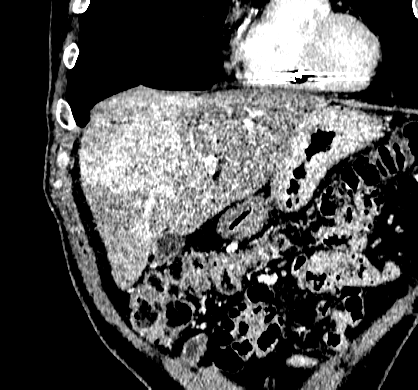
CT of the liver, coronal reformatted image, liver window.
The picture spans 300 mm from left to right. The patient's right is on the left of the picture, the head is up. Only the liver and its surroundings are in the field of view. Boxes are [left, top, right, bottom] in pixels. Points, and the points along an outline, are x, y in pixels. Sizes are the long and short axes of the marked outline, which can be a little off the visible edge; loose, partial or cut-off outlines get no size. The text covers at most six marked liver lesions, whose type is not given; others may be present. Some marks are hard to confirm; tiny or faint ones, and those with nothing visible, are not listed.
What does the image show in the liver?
A heterogeneous lesion is seen in the right lobe.
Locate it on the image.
Location on the image: (116, 209).